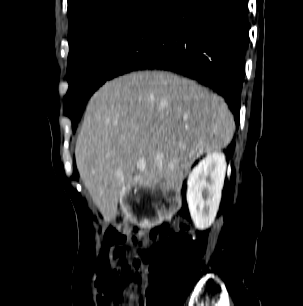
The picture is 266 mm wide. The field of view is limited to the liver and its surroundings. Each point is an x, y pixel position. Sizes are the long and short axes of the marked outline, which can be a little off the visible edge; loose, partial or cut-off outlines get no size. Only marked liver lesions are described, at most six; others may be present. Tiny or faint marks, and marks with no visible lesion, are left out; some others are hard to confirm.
Liver CT, portal venous phase, sagittal reformatted image, narrow liver window (level 100, width 180 HU).
FINDINGS: Hypoattenuating mass lesion in the right liver lobe. Its attenuation is about 55 HU; the adjacent liver is about 110 HU. It is partially enhancing, ranging from about 25 to 100 HU. Position: (145, 205).
Summary: Hypoattenuating mass lesion in the right liver lobe on this plane.